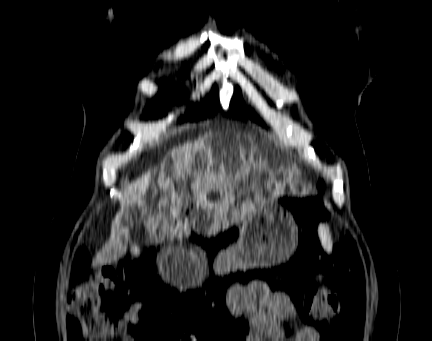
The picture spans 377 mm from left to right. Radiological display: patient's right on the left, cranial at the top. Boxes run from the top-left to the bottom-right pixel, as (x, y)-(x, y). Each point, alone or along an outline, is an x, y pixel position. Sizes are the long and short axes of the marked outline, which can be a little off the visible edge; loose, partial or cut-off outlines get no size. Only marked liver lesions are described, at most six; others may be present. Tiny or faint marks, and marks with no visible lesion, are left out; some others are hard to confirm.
Portal venous liver CT, coronal reformat, liver window, W 160 L 70.
FINDINGS: One marked liver lesion appears as two separate parts on this plane. (1a) Large hypoattenuating part, mainly in the left lobe, at (256, 164). (1b) 14 by 12 mm hypoattenuating part in the left lobe, outline (211, 189) (219, 189) (219, 191) (221, 192) (222, 197) (220, 199) (217, 199) (216, 202) (213, 202) (212, 199) (208, 199) (207, 197) (208, 192) (210, 192). Part 1a is hypoattenuating to the liver parenchyma by about 30 HU (45 versus 75 HU). It enhances only in part, measuring from about 20 to 80 HU. It may consist of adjoining lesions.